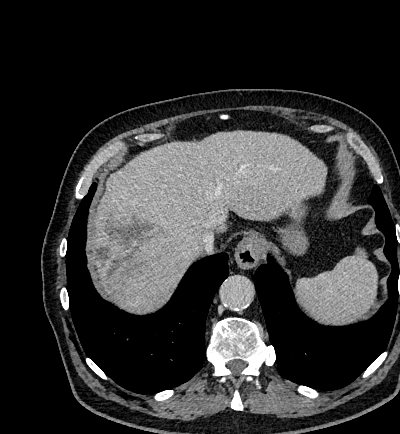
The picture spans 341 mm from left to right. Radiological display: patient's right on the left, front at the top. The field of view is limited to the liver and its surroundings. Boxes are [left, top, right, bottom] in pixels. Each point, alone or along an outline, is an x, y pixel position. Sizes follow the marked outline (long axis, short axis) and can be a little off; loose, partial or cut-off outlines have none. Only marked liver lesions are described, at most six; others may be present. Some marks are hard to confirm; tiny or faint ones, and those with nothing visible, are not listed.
Abdominal CT, portal venous phase, axial image, soft-tissue window, W 350 L 50.
This slice shows a large hypoattenuating lesion mostly in the right hepatic lobe, subcapsular. It is hypoattenuating to the liver parenchyma by about 20 HU (75 versus 95 HU). Position: (139, 270).